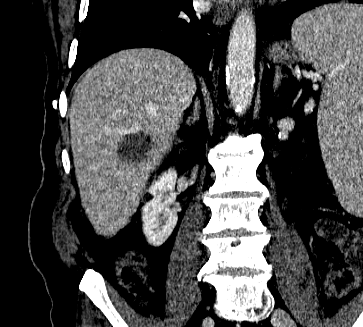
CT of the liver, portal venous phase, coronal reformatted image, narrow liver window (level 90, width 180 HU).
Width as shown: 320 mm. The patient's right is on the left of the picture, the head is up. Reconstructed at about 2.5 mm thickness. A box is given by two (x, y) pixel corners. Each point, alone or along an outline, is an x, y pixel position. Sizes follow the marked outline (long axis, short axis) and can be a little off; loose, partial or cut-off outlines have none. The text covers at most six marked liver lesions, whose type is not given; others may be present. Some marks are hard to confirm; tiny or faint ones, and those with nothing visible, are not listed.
{"findings": "There is a rounded poorly enhancing, hypoattenuating lesion in the right liver lobe, measuring about 34 by 28 mm.", "appearance": "It measures about 40 HU against about 95 HU in the liver around it.", "position": "It lies within (117, 132)-(151, 164).", "impression": "Rounded poorly enhancing, hypoattenuating lesion in the right liver lobe, up to 3.4 cm here."}